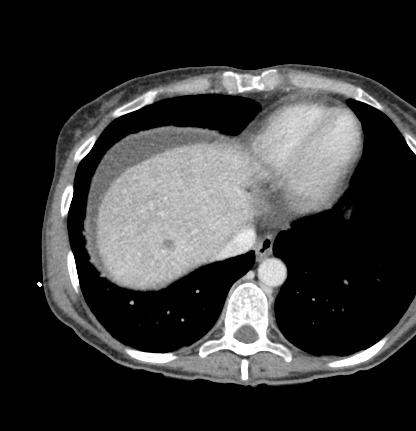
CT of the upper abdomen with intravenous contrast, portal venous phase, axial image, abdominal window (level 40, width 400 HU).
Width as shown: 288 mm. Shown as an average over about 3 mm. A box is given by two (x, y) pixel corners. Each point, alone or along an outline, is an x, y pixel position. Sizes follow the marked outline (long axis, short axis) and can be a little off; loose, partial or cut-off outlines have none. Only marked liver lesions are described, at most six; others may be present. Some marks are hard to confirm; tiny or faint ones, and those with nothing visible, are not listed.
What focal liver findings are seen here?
This slice shows two marked liver lesions. (1) Hypoattenuating lesion, 0.8 cm, in the right hepatic lobe, outline (165, 240) (171, 240) (173, 242) (173, 247) (171, 249) (168, 249) (163, 245). (2) Hypoattenuating lesion in the left hepatic lobe, at (248, 187). This slice passes near its upper end.